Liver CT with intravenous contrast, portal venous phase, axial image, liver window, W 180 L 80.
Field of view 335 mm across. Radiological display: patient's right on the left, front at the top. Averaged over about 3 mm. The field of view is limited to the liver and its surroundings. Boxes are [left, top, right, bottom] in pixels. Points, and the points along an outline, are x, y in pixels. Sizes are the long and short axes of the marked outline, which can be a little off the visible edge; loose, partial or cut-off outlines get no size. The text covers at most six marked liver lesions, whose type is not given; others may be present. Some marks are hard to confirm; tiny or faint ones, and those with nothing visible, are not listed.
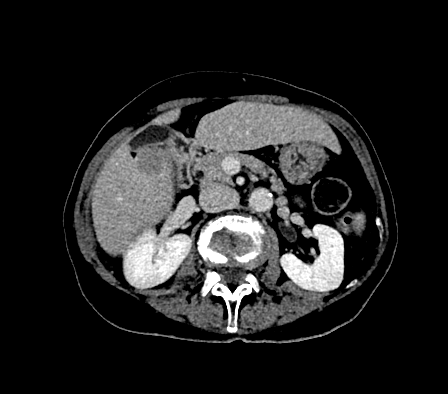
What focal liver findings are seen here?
This slice shows a round mildly hypoattenuating lesion in the liver. It is larger on the slices above.
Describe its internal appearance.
Its attenuation is about 75 HU; the adjacent liver is about 90 HU.
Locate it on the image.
It lies at (155, 160).